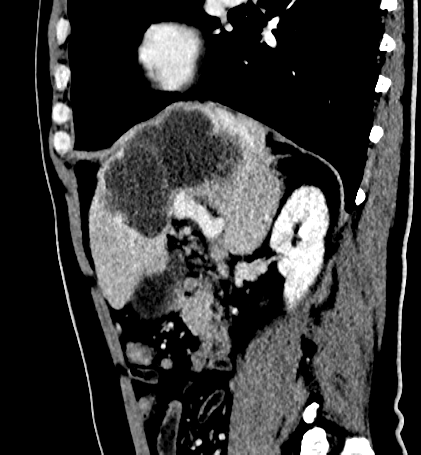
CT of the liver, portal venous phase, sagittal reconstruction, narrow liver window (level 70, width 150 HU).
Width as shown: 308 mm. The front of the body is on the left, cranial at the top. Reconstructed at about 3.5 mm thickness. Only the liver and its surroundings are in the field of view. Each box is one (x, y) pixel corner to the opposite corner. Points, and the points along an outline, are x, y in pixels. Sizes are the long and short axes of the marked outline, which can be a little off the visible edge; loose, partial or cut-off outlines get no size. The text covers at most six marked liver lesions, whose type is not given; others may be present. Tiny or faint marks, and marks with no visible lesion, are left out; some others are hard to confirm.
Description: This plane shows a hypoattenuating lesion in the liver, about 106 by 68 mm overall. It measures about 30 HU against about 95 HU in the liver around it. It may consist of adjoining lesions. Outline: 175,108 202,111 210,120 214,133 224,131 235,138 241,159 227,178 217,178 193,188 176,189 161,232 155,236 145,236 127,224 126,216 121,211 110,210 104,175 110,164 124,154 126,142 140,127 158,122.
Impression: Hypoattenuating lesion in the liver, 10.6 cm on this plane.